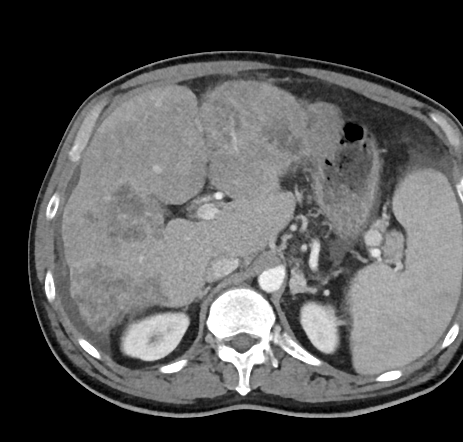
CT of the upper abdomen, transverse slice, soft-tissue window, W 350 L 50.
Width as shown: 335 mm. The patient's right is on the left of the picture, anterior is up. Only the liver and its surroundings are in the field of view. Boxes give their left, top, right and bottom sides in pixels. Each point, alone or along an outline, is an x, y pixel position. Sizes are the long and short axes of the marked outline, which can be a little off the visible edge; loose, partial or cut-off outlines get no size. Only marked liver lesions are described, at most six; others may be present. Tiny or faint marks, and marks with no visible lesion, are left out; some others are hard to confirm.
- Findings: One marked liver lesion appears as at least three separate parts on this slice. (1a) Large hypoattenuating part, in the right hepatic lobe, at (100, 295). This slice passes near its lower end. (1b) Hypoattenuating part, in the right liver lobe, at (122, 215). This slice passes near its lower end. (1c) Hypoattenuating part, in the left lobe, at (279, 135). It is larger on the slices above.
- Appearance: Part 1a measures about 60 HU against about 85 HU in the liver around it. Its outline is notched, as when neighboring lesions touch.